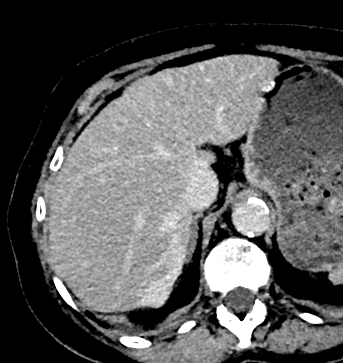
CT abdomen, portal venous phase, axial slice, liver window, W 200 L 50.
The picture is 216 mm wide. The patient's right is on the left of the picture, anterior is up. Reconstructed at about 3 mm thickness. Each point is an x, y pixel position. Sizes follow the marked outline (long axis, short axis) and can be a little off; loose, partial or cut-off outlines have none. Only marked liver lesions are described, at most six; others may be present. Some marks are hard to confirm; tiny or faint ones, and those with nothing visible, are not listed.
Findings: This slice shows a hyperattenuating lesion in the right lobe, toward the back. Its attenuation is about 105 HU; the adjacent liver is about 75 HU. Location on the image: (159, 294).
Conclusion: Hyperattenuating lesion in the right lobe on this slice.